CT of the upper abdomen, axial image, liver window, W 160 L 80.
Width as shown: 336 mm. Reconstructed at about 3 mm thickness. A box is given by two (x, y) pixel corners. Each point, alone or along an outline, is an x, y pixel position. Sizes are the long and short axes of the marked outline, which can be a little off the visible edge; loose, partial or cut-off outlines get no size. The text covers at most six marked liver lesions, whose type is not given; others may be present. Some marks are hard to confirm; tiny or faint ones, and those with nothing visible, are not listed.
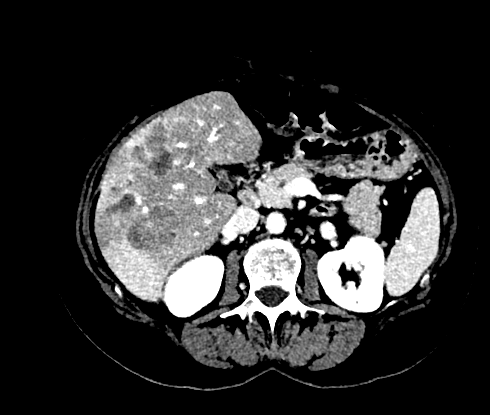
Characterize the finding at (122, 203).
Hypoattenuating lesion in the right lobe. It is hypoattenuating to the liver parenchyma by about 40 HU (65 versus 105 HU).
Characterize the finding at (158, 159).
Lobulated faintly hypoattenuating mass mostly in the right hepatic lobe. It is hypoattenuating to the liver parenchyma by about 15 HU (80 versus 95 HU). It is heterogeneous, ranging from about 45 to 120 HU. It may consist of adjoining lesions.
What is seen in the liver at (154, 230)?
Slightly hypoattenuating lesion in the right lobe. Its attenuation is about 85 HU; the adjacent liver is about 100 HU.